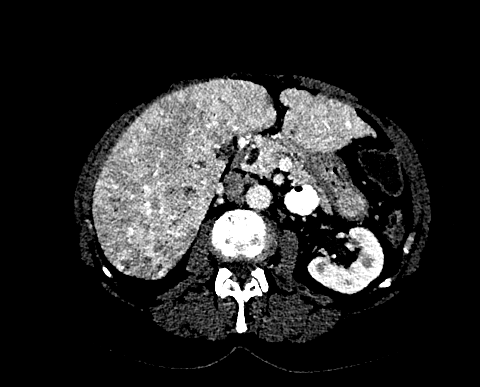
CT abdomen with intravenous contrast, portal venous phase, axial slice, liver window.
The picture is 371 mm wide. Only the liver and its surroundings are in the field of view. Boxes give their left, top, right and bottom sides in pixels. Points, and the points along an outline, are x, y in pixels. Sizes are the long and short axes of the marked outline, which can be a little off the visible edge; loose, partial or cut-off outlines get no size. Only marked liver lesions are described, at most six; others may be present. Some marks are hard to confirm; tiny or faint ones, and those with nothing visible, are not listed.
At least five marked liver lesions are seen on this slice. (1) Large mildly hypoattenuating lesion, in the right hepatic lobe, at (146, 259). (2) Faintly hypoattenuating lesion in the liver, at (176, 135). (3) Faintly hypoattenuating lesion, mainly in the right lobe, at (174, 206). (4) Hypoattenuating focal lesion, in the right hepatic lobe, at (117, 203). (5) Hypoattenuating lesion, in the left lobe, at (219, 138). Lesion 1 is hypoattenuating to the liver parenchyma by about 15 HU (110 versus 125 HU). It enhances unevenly, from about 75 to 145 HU. Its outline is notched, as when neighboring lesions touch.